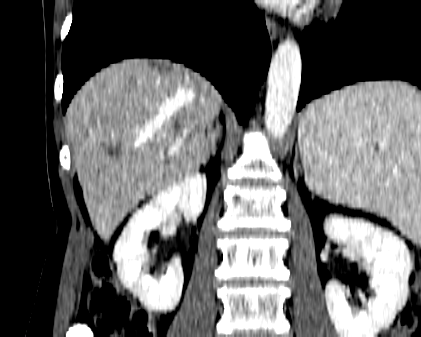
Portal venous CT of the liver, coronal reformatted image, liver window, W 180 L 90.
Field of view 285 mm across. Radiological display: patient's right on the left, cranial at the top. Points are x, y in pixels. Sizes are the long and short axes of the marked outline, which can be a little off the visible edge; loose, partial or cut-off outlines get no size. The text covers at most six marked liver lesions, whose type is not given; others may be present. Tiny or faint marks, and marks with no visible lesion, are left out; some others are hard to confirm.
- Findings: Two focal liver lesions are marked on this plane. (1) Hypoattenuating lesion, in the right liver lobe, subcapsular, at (163, 66). This plane passes near its edge. (2) 9 mm hypoattenuating lesion in the right liver lobe, at (114, 150). Lesion 2 is too small to characterize.
- Appearance: Lesion 1 measures about 75 HU against about 105 HU in the liver around it.
- Impression: Two liver lesions in the right lobe on this plane.